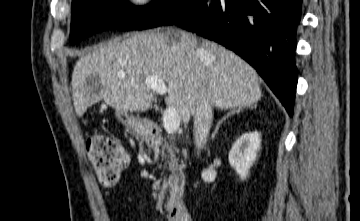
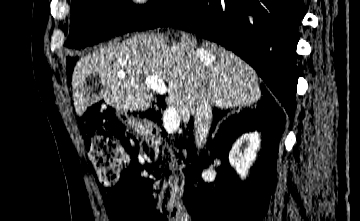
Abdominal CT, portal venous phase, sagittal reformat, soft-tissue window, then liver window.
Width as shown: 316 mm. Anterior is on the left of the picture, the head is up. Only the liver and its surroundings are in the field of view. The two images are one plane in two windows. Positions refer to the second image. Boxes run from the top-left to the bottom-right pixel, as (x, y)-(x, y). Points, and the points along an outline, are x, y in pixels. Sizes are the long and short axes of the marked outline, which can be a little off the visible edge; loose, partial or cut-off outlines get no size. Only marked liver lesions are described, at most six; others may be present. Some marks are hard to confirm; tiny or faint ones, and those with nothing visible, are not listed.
This plane shows at least two marked liver lesions. (1) Round hypoattenuating lesion, 2.0 x 1.7 cm, mainly in the left lobe, outline (90, 74) (99, 75) (102, 83) (102, 88) (99, 94) (96, 94) (95, 96) (93, 94) (89, 94) (88, 92) (86, 92) (84, 88) (85, 79) (87, 75). (2) Rounded hypoattenuating, poorly enhancing lesion, 1.5 x 1.5 cm, in the liver, outline (168, 31) (177, 31) (180, 35) (179, 42) (175, 43) (174, 45) (167, 45) (165, 42) (164, 35). Lesion 1's attenuation is about 40 HU; the adjacent liver is about 95 HU. It is well circumscribed.